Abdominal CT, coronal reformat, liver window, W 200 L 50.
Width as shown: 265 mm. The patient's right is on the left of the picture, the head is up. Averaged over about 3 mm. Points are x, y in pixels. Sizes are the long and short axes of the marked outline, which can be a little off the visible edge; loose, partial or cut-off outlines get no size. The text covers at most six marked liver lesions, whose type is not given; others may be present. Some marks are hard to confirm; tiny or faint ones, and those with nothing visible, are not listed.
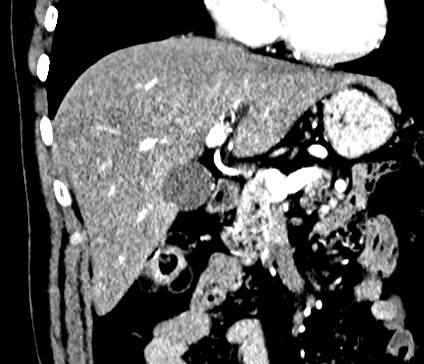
On this image: There is a hyperattenuating lesion in the left hepatic lobe. It is hyperattenuating to the liver parenchyma by about 25 HU (95 versus 70 HU). It lies at (387, 93).
Summary: Hyperattenuating lesion in the left hepatic lobe.